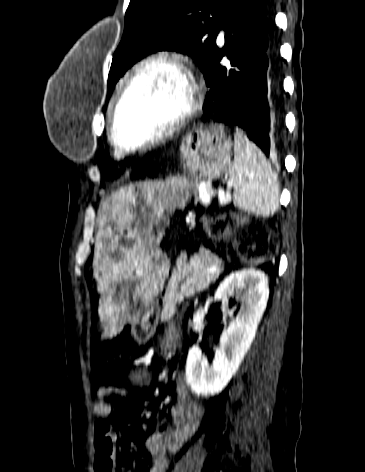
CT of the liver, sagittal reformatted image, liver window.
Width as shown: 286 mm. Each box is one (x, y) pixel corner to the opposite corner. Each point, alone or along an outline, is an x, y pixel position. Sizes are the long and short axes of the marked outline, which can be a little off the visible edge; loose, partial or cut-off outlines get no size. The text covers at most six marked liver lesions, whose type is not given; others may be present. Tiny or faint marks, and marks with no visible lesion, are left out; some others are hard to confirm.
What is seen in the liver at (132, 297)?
Hypoattenuating lesion mainly in the left lobe. It is hypoattenuating to the liver parenchyma by about 25 HU (75 versus 100 HU).
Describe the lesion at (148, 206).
Large hypoattenuating lesion mostly in the left hepatic lobe. It measures about 80 HU against about 100 HU in the liver around it. It may consist of adjoining lesions.